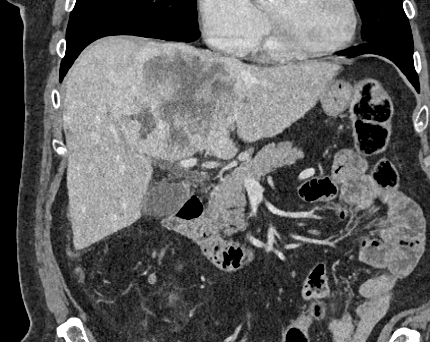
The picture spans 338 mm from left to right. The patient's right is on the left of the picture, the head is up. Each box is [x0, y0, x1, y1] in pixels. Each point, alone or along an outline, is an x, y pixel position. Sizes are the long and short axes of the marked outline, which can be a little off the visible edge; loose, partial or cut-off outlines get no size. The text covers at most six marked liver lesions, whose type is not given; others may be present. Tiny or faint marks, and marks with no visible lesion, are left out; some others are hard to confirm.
CT of the upper abdomen, portal venous phase, coronal reconstruction, abdominal window (level 40, width 400 HU).
A large lobulated hypoattenuating mass is seen in the liver. It measures about 65 HU against about 110 HU in the liver around it. It is partially enhancing, ranging from about 20 to 130 HU. It could be a cluster of lesions or two adjacent lesions that have merged. It lies at (191, 93).